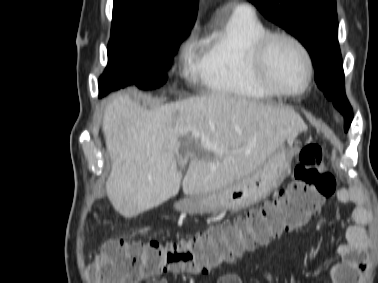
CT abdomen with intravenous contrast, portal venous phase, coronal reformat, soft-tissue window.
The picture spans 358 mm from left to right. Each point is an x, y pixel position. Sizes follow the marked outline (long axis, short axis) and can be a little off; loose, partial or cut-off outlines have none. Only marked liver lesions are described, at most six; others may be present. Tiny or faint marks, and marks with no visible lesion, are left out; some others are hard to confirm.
FINDINGS: Two focal liver lesions are marked on this plane. (1) Poorly enhancing, hypoattenuating mass, 3.4 x 1.7 cm overall, mostly in the left hepatic lobe, at (188, 146). (2) Hypoattenuating lesion in the liver, at (176, 113). Lesion 1 measures about 50 HU against about 115 HU in the liver around it. It could be a cluster of lesions or two adjacent lesions that have merged.
IMPRESSION: Multiple liver lesions, up to 3.4 cm here.